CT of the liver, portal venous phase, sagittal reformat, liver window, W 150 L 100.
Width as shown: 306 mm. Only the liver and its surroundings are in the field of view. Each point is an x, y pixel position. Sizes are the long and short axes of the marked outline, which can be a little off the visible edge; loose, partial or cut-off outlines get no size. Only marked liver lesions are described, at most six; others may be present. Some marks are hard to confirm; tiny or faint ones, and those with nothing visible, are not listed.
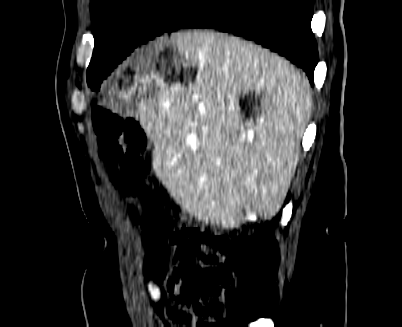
FINDINGS: Three marked liver lesions are seen on this plane. (1) Large hypoattenuating mass, in the right liver lobe, at (129, 82). (2) 23 by 21 mm round hypoattenuating lesion in the right liver lobe, at (251, 105). (3) 8 mm hyperattenuating focal lesion in the right liver lobe, at (248, 216). Lesion 1's attenuation is about 80 HU; the adjacent liver is about 115 HU. It enhances unevenly, from about 45 to 110 HU. It may consist of adjoining lesions.
Conclusion: Three liver lesions in the right lobe on this plane.